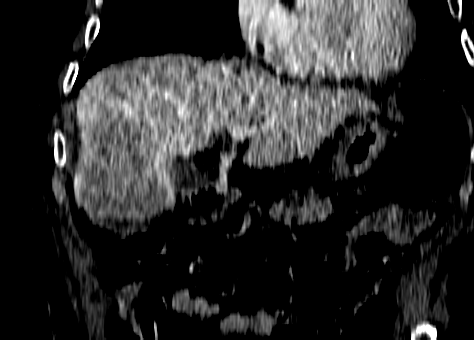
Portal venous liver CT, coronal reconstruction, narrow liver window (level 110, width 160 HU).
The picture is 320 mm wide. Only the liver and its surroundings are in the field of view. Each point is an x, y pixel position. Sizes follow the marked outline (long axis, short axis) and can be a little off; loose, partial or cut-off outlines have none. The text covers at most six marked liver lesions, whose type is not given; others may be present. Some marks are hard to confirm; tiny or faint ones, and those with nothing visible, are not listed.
There is a large lobulated hypoattenuating lesion in the right hepatic lobe, subcapsular. It is hypoattenuating to the liver parenchyma by about 35 HU (90 versus 125 HU). It enhances unevenly, from about 55 to 115 HU. It could be a cluster of lesions or two adjacent lesions that have merged. It lies at (120, 188).